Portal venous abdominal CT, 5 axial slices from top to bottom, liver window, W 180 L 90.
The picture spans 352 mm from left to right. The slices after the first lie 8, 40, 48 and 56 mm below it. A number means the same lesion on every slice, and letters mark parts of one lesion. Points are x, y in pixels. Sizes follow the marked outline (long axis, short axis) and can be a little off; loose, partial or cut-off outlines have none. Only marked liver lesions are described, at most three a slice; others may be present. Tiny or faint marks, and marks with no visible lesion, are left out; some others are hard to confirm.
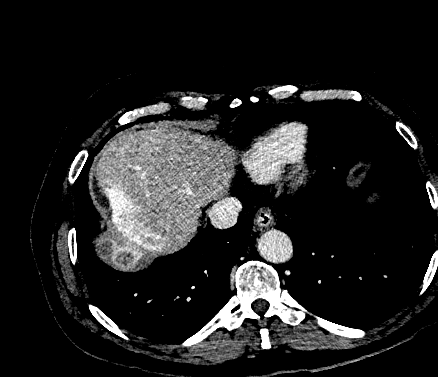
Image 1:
(1) This slice shows a hypoattenuating lesion in the right liver lobe, toward the back, subcapsular, about 32 x 15 mm overall. Its attenuation is about 70 HU; the adjacent liver is about 95 HU. It may consist of adjoining lesions.
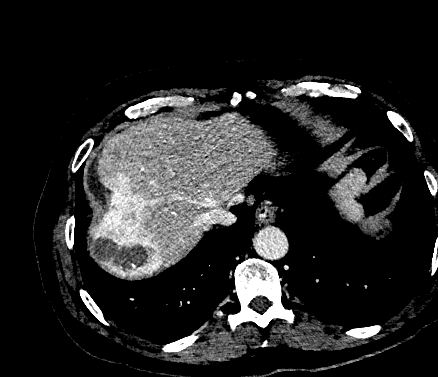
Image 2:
(1) Poorly enhancing, hypoattenuating mass in the right liver lobe, posteriorly, about 48 x 20 mm. It measures about 60 HU against about 125 HU in the liver around it. Its margin is well defined.
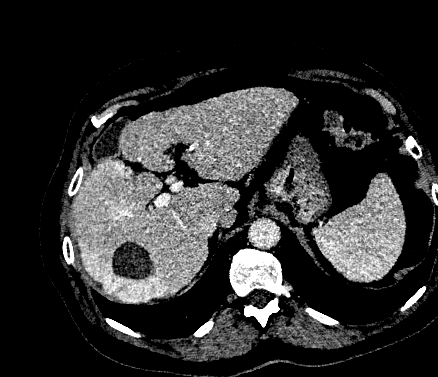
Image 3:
(2) There is a hypoattenuating mass lesion in the right lobe, toward the back, measuring about 34 x 29 mm. It measures about 30 HU against about 115 HU in the liver around it. It is well defined.
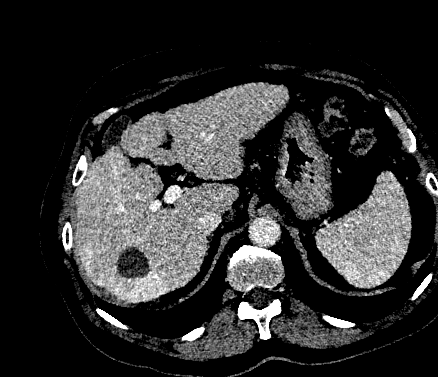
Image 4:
(2) A rounded hypoattenuating focal lesion is seen in the right liver lobe, posteriorly; it measures about 27 x 25 mm on this slice. Its attenuation is about 25 HU; the adjacent liver is about 115 HU. It is well defined.
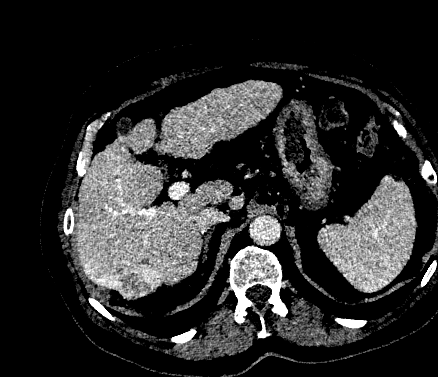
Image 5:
(2) Hypoattenuating lesion in the right liver lobe, posteriorly. It is larger on the slices above. It is hypoattenuating to the liver parenchyma by about 25 HU (90 versus 115 HU). Location on the image: (129, 286).
Summary: Two marked liver lesions are seen on these slices in the right lobe.